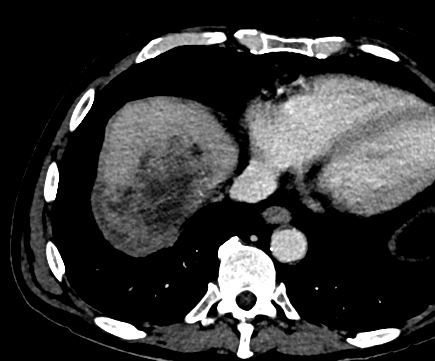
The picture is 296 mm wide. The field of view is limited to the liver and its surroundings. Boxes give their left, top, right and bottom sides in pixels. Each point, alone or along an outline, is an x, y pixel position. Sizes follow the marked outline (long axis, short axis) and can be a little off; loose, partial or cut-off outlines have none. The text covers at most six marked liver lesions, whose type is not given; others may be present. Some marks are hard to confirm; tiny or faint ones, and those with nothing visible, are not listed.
Portal venous abdominal CT, transverse slice, liver window, W 200 L 100.
- Findings: A large hypoattenuating lesion is seen mainly in the right lobe.
- Appearance: Its attenuation is about 55 HU; the adjacent liver is about 100 HU. It is partially enhancing, ranging from about 25 to 85 HU. It could be a cluster of lesions or two adjacent lesions that have merged.
- Position: It lies at (168, 177).
- Impression: Large hypoattenuating lesion mainly in the right lobe on this slice.